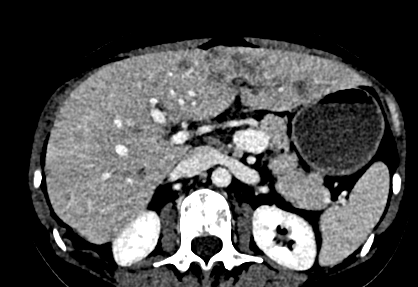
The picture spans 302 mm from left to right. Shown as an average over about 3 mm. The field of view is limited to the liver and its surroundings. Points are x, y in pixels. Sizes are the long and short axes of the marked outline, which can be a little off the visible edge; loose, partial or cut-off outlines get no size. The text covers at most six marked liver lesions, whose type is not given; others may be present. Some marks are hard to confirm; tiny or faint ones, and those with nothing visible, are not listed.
CT abdomen with intravenous contrast, portal venous phase, transverse slice, liver window, W 160 L 90.
Findings: There are at least five marked areas on this slice; they are parts of at least four liver lesions. (1a) Lobulated faintly hypoattenuating part in the left lobe, abutting the liver capsule, at (215, 57). (1b) Hypoattenuating part, in the left hepatic lobe, at (237, 61). (2) 12 by 10 mm round hypoattenuating lesion in the left hepatic lobe, at (301, 87). (3) Hypoattenuating lesion, 8 mm, in the left liver lobe, at (184, 64). (4) Hypoattenuating focal lesion, 7 mm, in the right liver lobe, at (141, 172). At this size, lesions 3 and 4 are too small to characterize. Part 1a's attenuation is about 85 HU; the adjacent liver is about 100 HU. It may consist of adjoining lesions.
Impression: Multiple liver lesions in both lobes. All are hypoattenuating to the liver.